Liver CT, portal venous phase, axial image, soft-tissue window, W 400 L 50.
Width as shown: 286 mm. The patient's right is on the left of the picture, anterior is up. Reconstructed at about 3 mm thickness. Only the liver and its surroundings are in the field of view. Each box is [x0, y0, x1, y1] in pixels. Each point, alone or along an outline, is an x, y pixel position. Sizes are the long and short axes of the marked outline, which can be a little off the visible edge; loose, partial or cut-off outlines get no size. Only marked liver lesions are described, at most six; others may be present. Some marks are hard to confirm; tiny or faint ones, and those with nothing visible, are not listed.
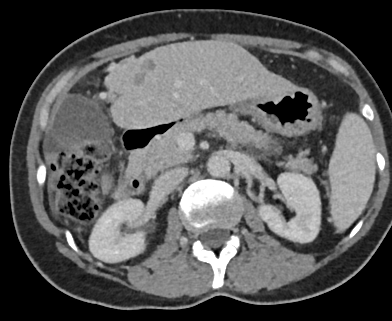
This slice shows two marked areas that join into one lesion outside it. (1a) 10 x 8 mm hypoattenuating part in the liver, outline 147,60 151,60 154,66 152,69 144,71 142,70 141,66. (1b) 9 x 7 mm hypoattenuating part in the liver, outline 137,74 143,74 143,80 140,84 136,84 134,82 134,77. Part 1a is hypoattenuating to the liver parenchyma by about 30 HU (70 versus 100 HU).